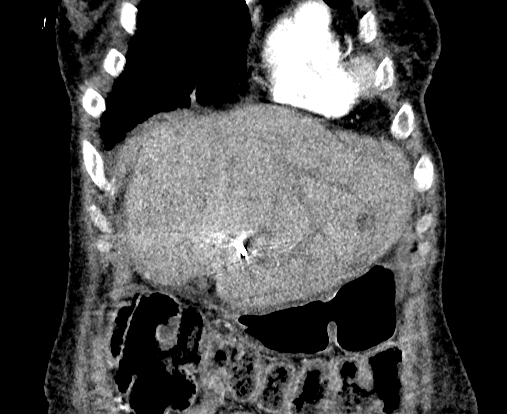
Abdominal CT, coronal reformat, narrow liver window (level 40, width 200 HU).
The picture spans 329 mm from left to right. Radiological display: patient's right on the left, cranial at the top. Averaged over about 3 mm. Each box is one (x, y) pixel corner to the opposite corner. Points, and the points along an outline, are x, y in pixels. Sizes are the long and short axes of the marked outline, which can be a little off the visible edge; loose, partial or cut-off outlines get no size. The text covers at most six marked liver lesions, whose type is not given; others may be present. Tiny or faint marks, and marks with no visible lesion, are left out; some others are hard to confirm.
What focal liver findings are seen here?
There is a round lesion in the left hepatic lobe, measuring about 12 x 11 mm.
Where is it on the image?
Its outline runs through 361,214 367,214 373,217 374,223 369,229 359,229 356,220.